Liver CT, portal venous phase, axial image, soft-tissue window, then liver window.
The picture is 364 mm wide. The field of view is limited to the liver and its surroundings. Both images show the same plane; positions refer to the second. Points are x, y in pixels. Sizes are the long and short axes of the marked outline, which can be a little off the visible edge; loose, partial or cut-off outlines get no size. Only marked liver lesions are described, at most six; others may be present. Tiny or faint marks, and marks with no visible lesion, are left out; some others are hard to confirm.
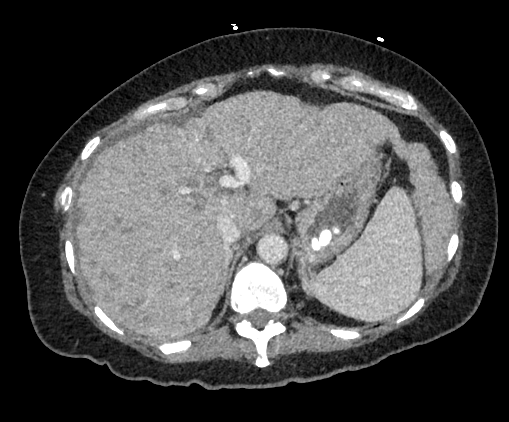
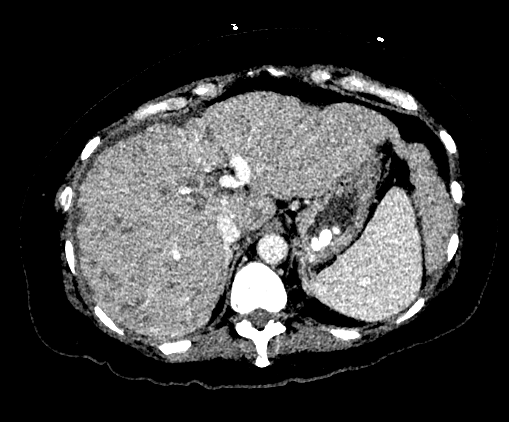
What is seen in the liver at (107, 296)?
Hypoattenuating lesion in the right hepatic lobe, posteriorly.
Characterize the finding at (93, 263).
Hypoattenuating lesion in the right liver lobe, about 4 mm. At this size it is too small to characterize.
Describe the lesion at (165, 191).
Hypoattenuating focal lesion in the right hepatic lobe.